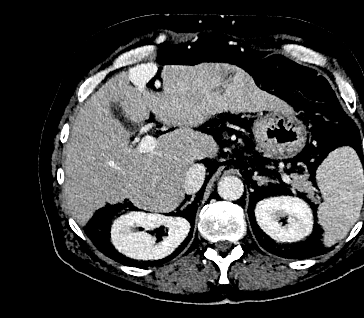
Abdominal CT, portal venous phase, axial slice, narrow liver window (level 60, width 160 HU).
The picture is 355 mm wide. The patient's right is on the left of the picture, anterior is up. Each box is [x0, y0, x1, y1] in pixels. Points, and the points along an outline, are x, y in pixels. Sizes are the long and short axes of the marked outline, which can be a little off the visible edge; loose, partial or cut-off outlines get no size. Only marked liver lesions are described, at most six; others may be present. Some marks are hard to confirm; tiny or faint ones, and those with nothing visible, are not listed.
FINDINGS: There is a slightly hypoattenuating focal lesion in the left liver lobe. Its attenuation is about 70 HU; the adjacent liver is about 85 HU. Position: (223, 75).
Impression: Slightly hypoattenuating focal lesion in the left liver lobe on this slice.